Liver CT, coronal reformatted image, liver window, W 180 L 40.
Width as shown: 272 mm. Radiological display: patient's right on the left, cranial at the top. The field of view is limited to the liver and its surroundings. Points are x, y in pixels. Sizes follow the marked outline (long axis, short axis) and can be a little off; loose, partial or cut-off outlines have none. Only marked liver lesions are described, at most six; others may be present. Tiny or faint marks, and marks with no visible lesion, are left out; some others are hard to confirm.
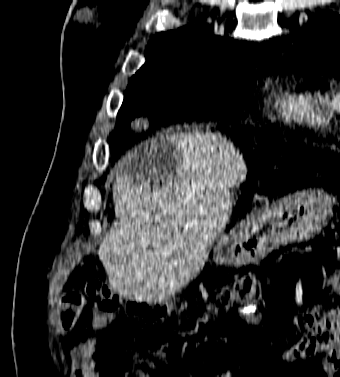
Round hypoattenuating focal lesion in the liver, subcapsular, about 49 x 42 mm. It measures about 15 HU against about 60 HU in the liver around it.